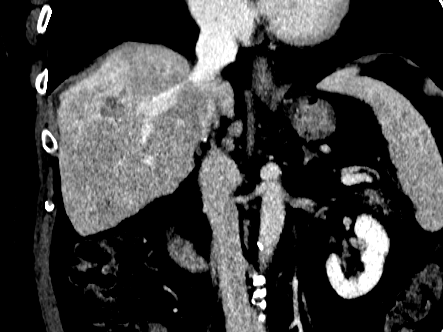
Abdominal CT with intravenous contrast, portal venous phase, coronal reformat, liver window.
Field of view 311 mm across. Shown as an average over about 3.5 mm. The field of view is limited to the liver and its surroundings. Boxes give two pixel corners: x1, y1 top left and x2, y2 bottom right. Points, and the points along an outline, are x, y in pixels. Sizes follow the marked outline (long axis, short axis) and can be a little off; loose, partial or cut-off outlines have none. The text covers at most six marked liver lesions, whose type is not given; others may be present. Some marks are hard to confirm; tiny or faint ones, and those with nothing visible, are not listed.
On this image: This plane shows two marked liver lesions. (1) 17 by 16 mm hypoattenuating lesion in the right liver lobe, outline 106,97 117,98 123,106 121,115 102,115 100,108 104,98. (2) Hypoattenuating lesion, in the right liver lobe, at (103, 210). Lesion 1 measures about 90 HU against about 125 HU in the liver around it.
Impression: Multiple liver lesions in the right lobe.